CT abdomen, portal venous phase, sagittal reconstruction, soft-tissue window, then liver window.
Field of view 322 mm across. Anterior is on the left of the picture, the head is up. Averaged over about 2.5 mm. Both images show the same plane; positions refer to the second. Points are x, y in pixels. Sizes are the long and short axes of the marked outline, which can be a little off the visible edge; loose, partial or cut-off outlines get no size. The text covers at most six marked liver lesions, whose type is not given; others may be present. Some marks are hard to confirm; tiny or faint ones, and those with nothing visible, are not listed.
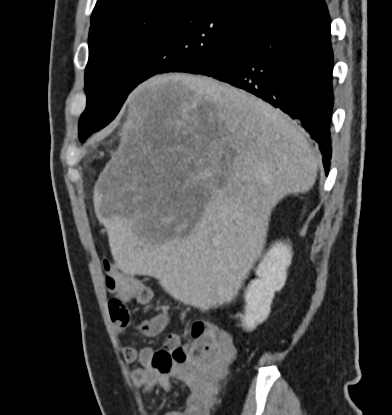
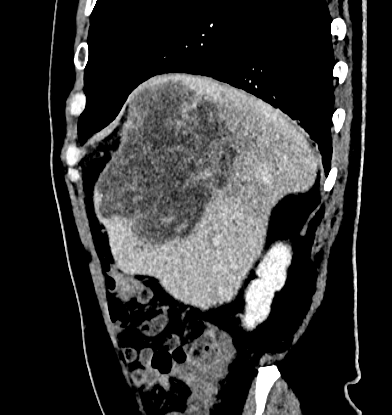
- Findings: There is a hypoattenuating, poorly enhancing lesion in the right hepatic lobe, measuring about 141 by 100 mm.
- Appearance: Its attenuation is about 40 HU; the adjacent liver is about 80 HU.
- Impression: Hypoattenuating, poorly enhancing lesion in the right hepatic lobe, 14.1 cm on this plane.